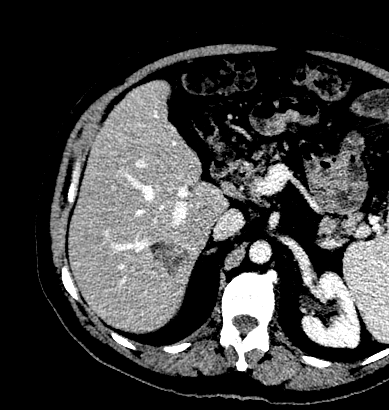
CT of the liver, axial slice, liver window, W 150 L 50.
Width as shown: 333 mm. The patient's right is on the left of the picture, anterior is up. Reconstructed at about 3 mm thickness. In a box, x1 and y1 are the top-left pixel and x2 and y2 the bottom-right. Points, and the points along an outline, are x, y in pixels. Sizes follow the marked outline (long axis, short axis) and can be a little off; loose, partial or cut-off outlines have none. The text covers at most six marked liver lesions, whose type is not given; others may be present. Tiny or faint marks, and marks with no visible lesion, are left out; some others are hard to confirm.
There is a hypoattenuating lesion in the right hepatic lobe, measuring about 33 x 22 mm. It measures about 40 HU against about 70 HU in the liver around it. It lies within x1=150 y1=241 x2=186 y2=273.